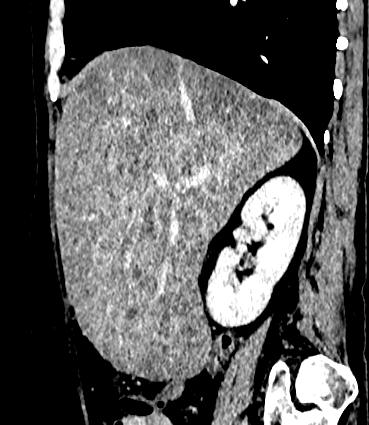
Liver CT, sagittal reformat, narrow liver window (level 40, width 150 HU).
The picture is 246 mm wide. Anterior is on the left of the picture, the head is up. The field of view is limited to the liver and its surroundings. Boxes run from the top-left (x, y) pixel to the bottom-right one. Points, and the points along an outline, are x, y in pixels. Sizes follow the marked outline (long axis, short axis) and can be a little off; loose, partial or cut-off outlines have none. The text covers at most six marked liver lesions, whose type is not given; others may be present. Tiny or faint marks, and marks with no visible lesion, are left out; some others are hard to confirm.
Description: There are at least eight marked areas on this plane; they are parts of at least four liver lesions. (1a) Part, in the liver, at (204, 198). Only its margin lies in this plane. (1b) Hypoattenuating part in the liver, at (151, 218). This plane passes near its edge. (1c) Mildly hypoattenuating part, in the right hepatic lobe, toward the back, at (284, 125). This plane passes near its edge. (2) Faintly hypoattenuating lesion, in the right liver lobe, toward the back, at (259, 111). (3) Hypoattenuating focal lesion, in the liver, at (147, 367). (1d) Hypoattenuating part in the liver, at (140, 275). This plane passes near its edge.
Summary: Multiple liver lesions.